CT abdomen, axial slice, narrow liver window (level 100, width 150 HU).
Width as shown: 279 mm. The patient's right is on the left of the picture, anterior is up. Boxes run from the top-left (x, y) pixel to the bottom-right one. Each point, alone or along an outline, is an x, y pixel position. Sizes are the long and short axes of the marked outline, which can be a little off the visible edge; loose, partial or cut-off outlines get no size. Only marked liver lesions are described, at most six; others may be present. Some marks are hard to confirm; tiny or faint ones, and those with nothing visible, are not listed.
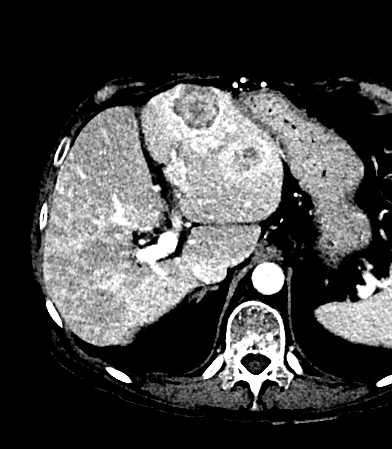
Two marked liver lesions are seen on this slice. (1) 3.6 x 3.2 cm hypoattenuating lesion in the left liver lobe, outline 184,86 213,88 218,92 218,111 212,124 208,127 190,127 182,117 173,111 172,106 176,96 175,92 178,88. (2) Lesion, 2.1 x 1.5 cm, in the left lobe, outline 247,147 256,148 260,153 259,159 248,169 238,170 234,163 234,155. Lesion 1 is hypoattenuating to the liver parenchyma by about 30 HU (120 versus 150 HU). It is heterogeneous, ranging from about 90 to 145 HU.